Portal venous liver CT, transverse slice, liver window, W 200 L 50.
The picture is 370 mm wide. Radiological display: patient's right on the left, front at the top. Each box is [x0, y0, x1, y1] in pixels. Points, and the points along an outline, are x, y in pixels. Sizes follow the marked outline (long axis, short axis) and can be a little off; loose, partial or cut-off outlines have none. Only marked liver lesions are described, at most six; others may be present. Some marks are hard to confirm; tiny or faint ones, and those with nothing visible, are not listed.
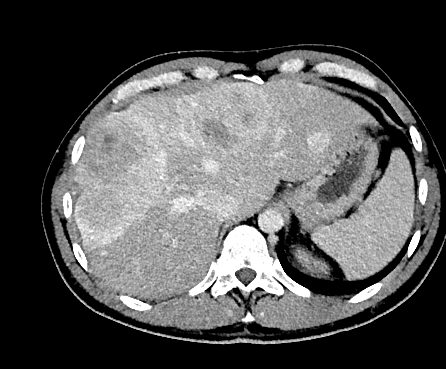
Three focal liver lesions are marked on this slice. (1) 11.0 x 6.9 cm slightly hyperattenuating lesion in the right hepatic lobe, within [75, 115, 161, 242]. (2) Lesion with heterogeneous contrast enhancement, mostly in the left hepatic lobe, at (225, 118). (3) Hyperattenuating focal lesion, 1.6 x 1.3 cm, in the left lobe, within [308, 134, 326, 148]. Lesion 1 is hyperattenuating to the liver parenchyma by about 10 HU (90 versus 80 HU).